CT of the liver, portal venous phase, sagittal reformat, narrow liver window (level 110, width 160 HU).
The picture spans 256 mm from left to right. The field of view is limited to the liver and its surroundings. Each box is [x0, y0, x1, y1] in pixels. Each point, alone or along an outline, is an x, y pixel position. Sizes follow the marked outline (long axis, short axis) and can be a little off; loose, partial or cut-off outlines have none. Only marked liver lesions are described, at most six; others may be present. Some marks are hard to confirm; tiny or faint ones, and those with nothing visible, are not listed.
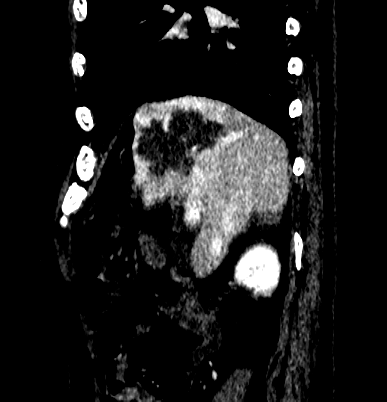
- Findings: There is a large lobulated mass lesion with heterogeneous contrast enhancement mostly in the right hepatic lobe, abutting the liver capsule.
- Appearance: It could be a cluster of lesions or two adjacent lesions that have merged.
- Position: (171, 138).
- Impression: Large lobulated mass lesion with heterogeneous contrast enhancement mostly in the right hepatic lobe.